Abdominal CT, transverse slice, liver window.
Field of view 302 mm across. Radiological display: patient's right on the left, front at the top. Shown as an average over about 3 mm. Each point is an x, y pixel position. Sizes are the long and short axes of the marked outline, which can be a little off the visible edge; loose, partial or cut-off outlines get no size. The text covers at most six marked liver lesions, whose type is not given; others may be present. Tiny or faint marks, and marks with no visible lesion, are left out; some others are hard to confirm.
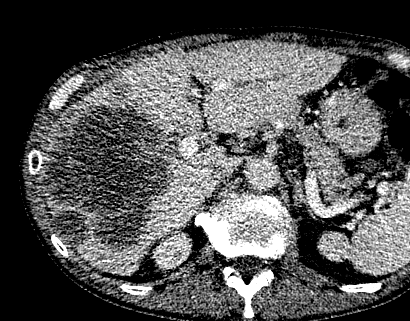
{"findings": "This slice shows at least two marked areas that join into one lesion outside it. (1a) 108 by 96 mm hypoattenuating part in the right lobe, at (110, 161). (1b) 29 by 22 mm ovoid hypoattenuating part in the right liver lobe, posteriorly, at (73, 226).", "appearance": "Part 1a measures about 35 HU against about 85 HU in the liver around it."}